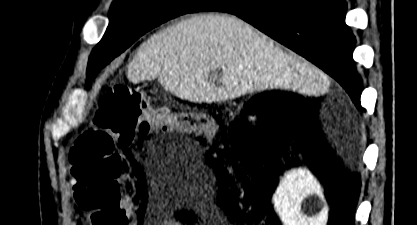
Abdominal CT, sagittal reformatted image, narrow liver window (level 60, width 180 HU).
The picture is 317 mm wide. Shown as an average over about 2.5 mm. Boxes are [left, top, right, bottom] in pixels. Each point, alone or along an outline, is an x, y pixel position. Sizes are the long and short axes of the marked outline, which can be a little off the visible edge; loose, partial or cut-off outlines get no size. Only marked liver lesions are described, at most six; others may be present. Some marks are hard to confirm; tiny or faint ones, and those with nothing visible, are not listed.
On this image: Hypoattenuating lesion in the right hepatic lobe, about 16 by 13 mm. Its attenuation is about 55 HU; the adjacent liver is about 90 HU. Its bounding box is [207, 68, 223, 87].
Impression: Hypoattenuating lesion in the right hepatic lobe, 1.6 cm on this plane.